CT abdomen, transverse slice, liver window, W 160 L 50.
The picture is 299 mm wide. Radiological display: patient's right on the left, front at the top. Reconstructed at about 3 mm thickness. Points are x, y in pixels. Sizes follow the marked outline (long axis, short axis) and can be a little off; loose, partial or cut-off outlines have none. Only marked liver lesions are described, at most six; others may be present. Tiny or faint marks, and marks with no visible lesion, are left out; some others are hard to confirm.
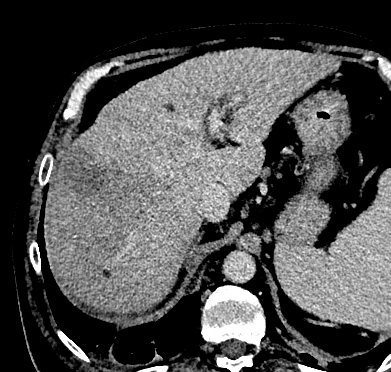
On this image: This slice shows at least three marked liver lesions. (1) Large mildly hypoattenuating lesion mostly in the right hepatic lobe, at (78, 170). (2) 0.7 cm hypoattenuating lesion in the left lobe, at (169, 107). (3) 0.7 x 0.5 cm hypoattenuating lesion in the right lobe, toward the back, at (106, 273). Lesion 3 is too small to characterize. Lesion 1 measures about 40 HU against about 55 HU in the liver around it.
Summary: Multiple liver lesions in both lobes. All are hypoattenuating to the liver.